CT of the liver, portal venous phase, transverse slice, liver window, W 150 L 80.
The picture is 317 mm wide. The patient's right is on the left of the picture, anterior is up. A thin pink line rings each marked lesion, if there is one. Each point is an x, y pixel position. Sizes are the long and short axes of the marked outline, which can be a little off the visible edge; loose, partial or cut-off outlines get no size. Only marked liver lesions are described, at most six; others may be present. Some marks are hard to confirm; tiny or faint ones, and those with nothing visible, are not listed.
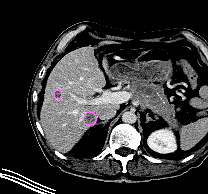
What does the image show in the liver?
Two focal liver lesions are marked on this slice. (1) 18 by 17 mm rounded hypoattenuating lesion in the right hepatic lobe, at (90, 118). (2) 11 by 10 mm rounded hypoattenuating lesion in the right liver lobe, at (57, 94).
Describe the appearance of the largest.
Lesion 1's attenuation is about 70 HU; the adjacent liver is about 95 HU.